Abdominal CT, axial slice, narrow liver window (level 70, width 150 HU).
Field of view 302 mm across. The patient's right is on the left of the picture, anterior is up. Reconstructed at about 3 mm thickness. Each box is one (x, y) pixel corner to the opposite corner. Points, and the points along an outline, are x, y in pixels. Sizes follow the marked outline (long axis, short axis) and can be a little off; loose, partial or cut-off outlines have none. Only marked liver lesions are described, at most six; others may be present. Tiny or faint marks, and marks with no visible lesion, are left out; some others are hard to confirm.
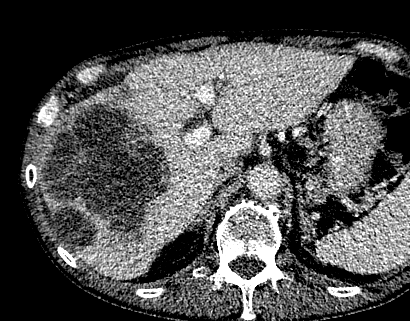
There are three marked areas on this slice; they are parts of two liver lesions. (1a) 103 x 90 mm hypoattenuating part in the right hepatic lobe, within (39, 102) to (169, 237). (1b) 37 x 26 mm hypoattenuating part in the right lobe, posteriorly, within (49, 206) to (96, 247). (2) Hypoattenuating focal lesion, in the right lobe, toward the front, at (124, 91). Part 1a measures about 30 HU against about 80 HU in the liver around it.